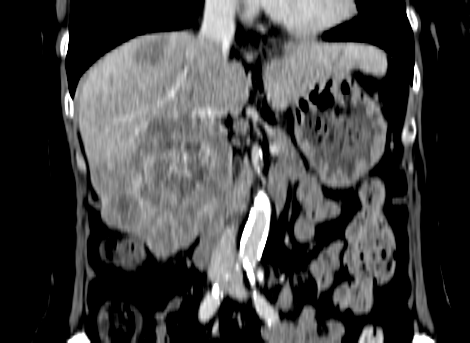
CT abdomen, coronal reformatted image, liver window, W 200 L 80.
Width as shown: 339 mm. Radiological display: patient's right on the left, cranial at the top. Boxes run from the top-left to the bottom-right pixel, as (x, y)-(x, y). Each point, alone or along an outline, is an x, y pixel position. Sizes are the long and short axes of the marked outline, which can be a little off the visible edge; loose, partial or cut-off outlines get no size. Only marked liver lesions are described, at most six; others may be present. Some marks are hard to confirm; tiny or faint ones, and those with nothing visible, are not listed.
- Findings: This plane shows two marked liver lesions. (1) Large slightly hypoattenuating mass, mostly in the right hepatic lobe, at (179, 165). (2) 28 by 21 mm hypoattenuating lesion in the liver, outline (145, 38) (165, 38) (166, 42) (163, 61) (160, 61) (159, 65) (153, 65) (152, 68) (146, 68) (145, 65) (140, 65) (140, 62) (134, 61) (133, 58) (134, 49) (137, 48) (139, 42) (144, 42).
- Appearance: Lesion 1 measures about 80 HU against about 95 HU in the liver around it. It may consist of adjoining lesions.
- Impression: Multiple liver lesions.